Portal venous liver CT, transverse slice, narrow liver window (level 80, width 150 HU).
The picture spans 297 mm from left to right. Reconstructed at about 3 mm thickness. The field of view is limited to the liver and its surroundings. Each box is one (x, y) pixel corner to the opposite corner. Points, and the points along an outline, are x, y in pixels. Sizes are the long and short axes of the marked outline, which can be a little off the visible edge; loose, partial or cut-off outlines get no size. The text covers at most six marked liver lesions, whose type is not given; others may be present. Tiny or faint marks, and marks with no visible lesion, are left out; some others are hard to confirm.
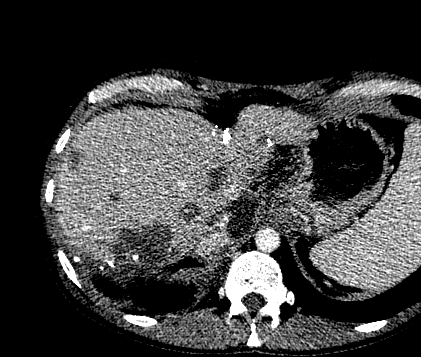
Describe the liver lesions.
This slice shows five marked liver lesions. (1) Oval poorly enhancing, hypoattenuating mass lesion, 44 by 29 mm, in the liver, within (110, 225) to (171, 265). (2) Poorly enhancing, hypoattenuating focal lesion, 19 by 15 mm, in the liver, within (208, 167) to (228, 191). (3) 14 by 13 mm rounded poorly enhancing, hypoattenuating lesion in the liver, within (181, 203) to (199, 221). (4) Ovoid poorly enhancing, hypoattenuating lesion, in the liver, at (75, 157). It is larger on the slices below. (5) 6 by 4 mm hypoattenuating focal lesion in the liver, within (110, 195) to (118, 200). Lesion 5 is too small to characterize.
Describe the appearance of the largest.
Lesion 1 is hypoattenuating to the liver parenchyma by about 45 HU (40 versus 85 HU).